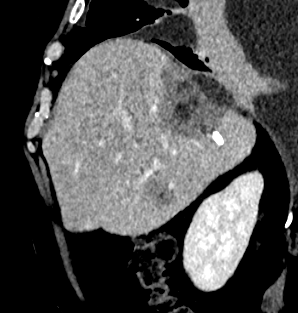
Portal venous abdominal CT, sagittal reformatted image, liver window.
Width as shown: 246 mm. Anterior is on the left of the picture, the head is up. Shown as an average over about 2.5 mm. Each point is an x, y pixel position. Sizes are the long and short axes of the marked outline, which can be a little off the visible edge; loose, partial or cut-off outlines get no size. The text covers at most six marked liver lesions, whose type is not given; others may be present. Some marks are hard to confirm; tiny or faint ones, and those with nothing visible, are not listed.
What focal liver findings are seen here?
At least two marked liver lesions are seen on this plane. (1) Hypoattenuating lesion, 6.7 x 6.5 cm, in the right liver lobe, abutting the liver capsule, at (190, 102). (2) 2.4 x 1.9 cm ovoid hypoattenuating lesion in the right lobe, at (160, 195).
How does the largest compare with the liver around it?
Lesion 1 is hypoattenuating to the liver parenchyma by about 40 HU (65 versus 105 HU). It enhances only in part, measuring from about 25 to 85 HU.